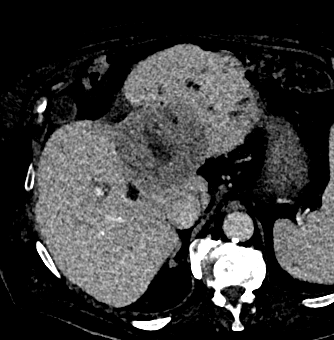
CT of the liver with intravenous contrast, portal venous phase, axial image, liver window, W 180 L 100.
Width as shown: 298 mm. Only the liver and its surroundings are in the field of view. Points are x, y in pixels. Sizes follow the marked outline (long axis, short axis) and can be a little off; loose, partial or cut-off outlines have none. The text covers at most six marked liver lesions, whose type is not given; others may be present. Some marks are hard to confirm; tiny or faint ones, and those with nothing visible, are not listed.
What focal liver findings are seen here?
Two marked liver lesions are seen on this slice. (1) Large hypoattenuating lesion in the liver, at (162, 146). (2) Oval hypoattenuating lesion, 1.6 x 1.1 cm, in the right hepatic lobe, at (132, 193).
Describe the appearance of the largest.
Lesion 1 is hypoattenuating to the liver parenchyma by about 25 HU (75 versus 100 HU). It enhances only in part, measuring from about 30 to 90 HU.